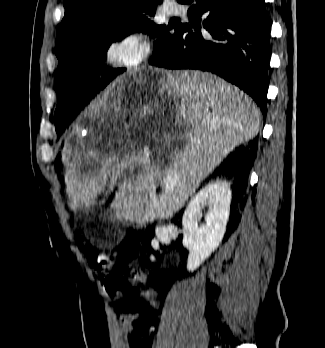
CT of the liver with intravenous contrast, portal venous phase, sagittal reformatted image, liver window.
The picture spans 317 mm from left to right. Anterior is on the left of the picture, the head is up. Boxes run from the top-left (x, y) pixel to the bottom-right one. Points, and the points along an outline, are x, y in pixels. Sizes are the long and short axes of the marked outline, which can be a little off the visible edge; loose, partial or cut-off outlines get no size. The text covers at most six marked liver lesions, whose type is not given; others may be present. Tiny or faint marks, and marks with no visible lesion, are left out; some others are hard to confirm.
This plane shows two marked areas that join into one lesion outside it. (1a) Large lobulated hypoattenuating part, in the liver, at (137, 113). (1b) Hypoattenuating part, in the liver, at (131, 174). Part 1a measures about 45 HU against about 85 HU in the liver around it. It may consist of adjoining lesions. It contains markedly hyperattenuating material (over 300 HU) at (84, 132).